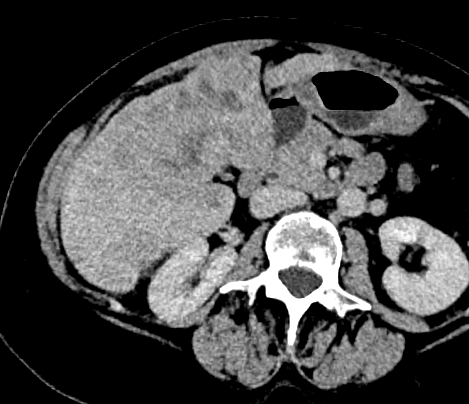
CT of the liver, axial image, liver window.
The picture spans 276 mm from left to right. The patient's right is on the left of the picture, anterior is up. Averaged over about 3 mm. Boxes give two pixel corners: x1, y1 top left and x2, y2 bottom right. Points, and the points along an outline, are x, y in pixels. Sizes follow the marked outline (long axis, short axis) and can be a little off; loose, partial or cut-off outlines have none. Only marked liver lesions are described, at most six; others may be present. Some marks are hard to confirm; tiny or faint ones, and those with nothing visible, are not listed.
This slice shows a large heterogeneous lesion in the liver. Its outline is notched, as when neighboring lesions touch. Location on the image: (188, 116).